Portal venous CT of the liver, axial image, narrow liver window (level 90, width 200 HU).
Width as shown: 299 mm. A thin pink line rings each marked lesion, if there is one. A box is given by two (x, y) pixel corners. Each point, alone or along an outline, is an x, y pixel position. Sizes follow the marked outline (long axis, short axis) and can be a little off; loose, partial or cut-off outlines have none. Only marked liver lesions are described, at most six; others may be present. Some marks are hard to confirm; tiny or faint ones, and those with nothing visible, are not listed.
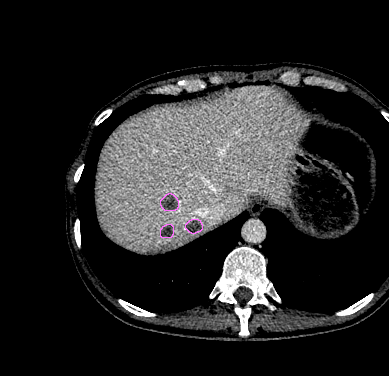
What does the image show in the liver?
Three marked liver lesions are seen on this slice. (1) Round hypoattenuating, poorly enhancing lesion, 13 by 12 mm, in the right hepatic lobe, at (169, 202). (2) Poorly enhancing, hypoattenuating lesion, 12 by 10 mm, in the liver, at (193, 226). (3) 11 by 9 mm rounded hypoattenuating lesion in the right liver lobe, at (167, 231).
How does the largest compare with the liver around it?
Lesion 1's attenuation is about 50 HU; the adjacent liver is about 110 HU.